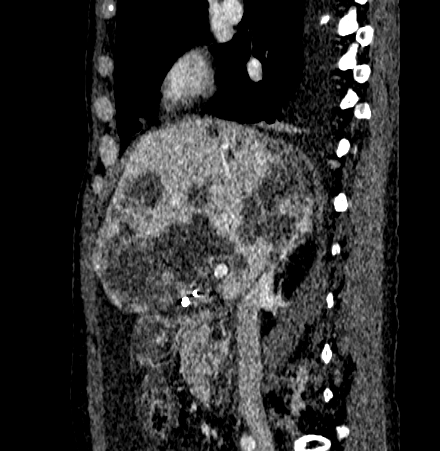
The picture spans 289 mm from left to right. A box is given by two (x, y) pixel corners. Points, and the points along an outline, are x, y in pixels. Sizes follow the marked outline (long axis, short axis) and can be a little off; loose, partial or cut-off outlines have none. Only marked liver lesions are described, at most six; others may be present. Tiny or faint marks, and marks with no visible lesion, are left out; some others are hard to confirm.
CT of the upper abdomen with intravenous contrast, portal venous phase, sagittal reformat, liver window.
On this image: There are at least four marked areas on this plane; they are parts of at least three liver lesions. (1a) Large hypoattenuating part in the liver, at (155, 272). (1b) Lobulated hypoattenuating part, 76 x 45 mm overall, in the liver, within (238, 143)-(316, 258). (2) Rounded poorly enhancing, hypoattenuating lesion, 10 x 9 mm, in the liver, within (207, 122)-(219, 136). (3) Hypoattenuating focal lesion, 6 mm, in the liver, within (227, 151)-(234, 159). Part 1a's attenuation is about 55 HU; the adjacent liver is about 110 HU. It enhances only in part, measuring from about 25 to 95 HU. It could be a cluster of lesions or two adjacent lesions that have merged.
Impression: Multiple liver lesions. All are hypoattenuating to the liver.